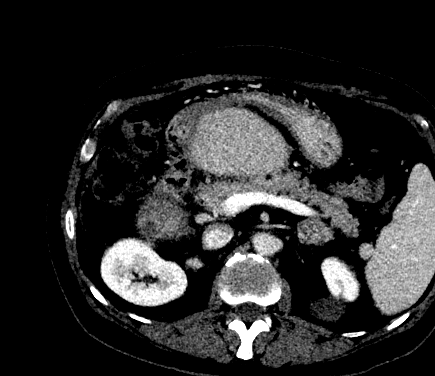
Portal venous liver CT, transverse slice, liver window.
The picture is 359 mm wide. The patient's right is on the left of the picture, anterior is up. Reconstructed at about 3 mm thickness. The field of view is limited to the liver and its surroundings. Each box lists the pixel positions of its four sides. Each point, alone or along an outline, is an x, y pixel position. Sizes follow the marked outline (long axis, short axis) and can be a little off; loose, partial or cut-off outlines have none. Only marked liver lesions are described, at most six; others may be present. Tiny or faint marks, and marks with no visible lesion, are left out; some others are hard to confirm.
FINDINGS: This slice shows a poorly enhancing, hypoattenuating lesion in the right lobe. It is larger on the slices above. It is hypoattenuating to the liver parenchyma by about 70 HU (55 versus 125 HU). Location on the image: (149, 229).
Summary: Poorly enhancing, hypoattenuating lesion in the right lobe on this slice.